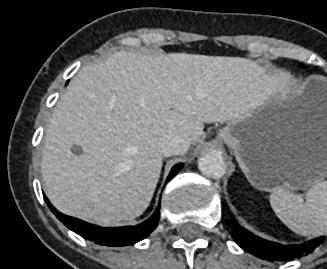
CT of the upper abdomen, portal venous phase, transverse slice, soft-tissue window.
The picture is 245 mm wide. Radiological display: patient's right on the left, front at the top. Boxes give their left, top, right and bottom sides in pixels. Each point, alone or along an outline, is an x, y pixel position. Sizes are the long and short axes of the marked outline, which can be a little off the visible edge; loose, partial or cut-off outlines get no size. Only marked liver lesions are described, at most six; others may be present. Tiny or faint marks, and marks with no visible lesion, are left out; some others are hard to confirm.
Hypoattenuating lesion in the right liver lobe, about 10 by 8 mm. It measures about 20 HU against about 100 HU in the liver around it. Its margin is well defined. It lies within left=71, top=144, right=82, bottom=155.